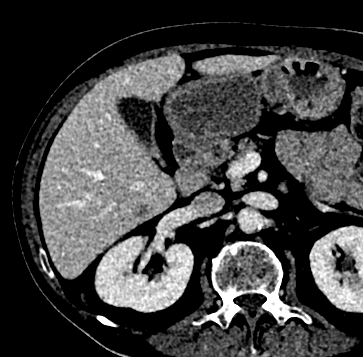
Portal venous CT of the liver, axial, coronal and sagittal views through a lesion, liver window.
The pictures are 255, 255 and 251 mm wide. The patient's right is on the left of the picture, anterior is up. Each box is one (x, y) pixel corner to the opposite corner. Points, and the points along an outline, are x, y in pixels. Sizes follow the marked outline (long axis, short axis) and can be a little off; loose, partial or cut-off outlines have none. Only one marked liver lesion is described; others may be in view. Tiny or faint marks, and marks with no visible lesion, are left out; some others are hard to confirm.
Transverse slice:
This slice shows a hypoattenuating focal lesion in the right lobe, about 12 by 10 mm. It is hypoattenuating to the liver parenchyma by about 35 HU (70 versus 105 HU). Position: (132, 204) to (148, 217).
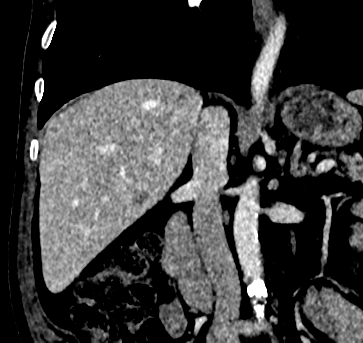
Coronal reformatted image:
12 by 10 mm. Location on the image: (132, 191) to (148, 204).
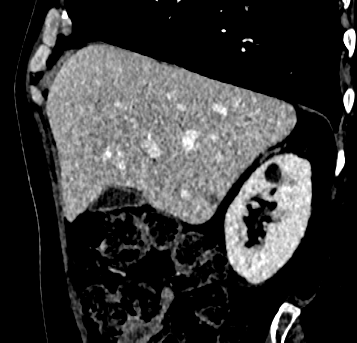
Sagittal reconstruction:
11 by 9 mm. It lies within (204, 191) to (218, 204).
Conclusion: Hypoattenuating focal lesion in the right lobe.